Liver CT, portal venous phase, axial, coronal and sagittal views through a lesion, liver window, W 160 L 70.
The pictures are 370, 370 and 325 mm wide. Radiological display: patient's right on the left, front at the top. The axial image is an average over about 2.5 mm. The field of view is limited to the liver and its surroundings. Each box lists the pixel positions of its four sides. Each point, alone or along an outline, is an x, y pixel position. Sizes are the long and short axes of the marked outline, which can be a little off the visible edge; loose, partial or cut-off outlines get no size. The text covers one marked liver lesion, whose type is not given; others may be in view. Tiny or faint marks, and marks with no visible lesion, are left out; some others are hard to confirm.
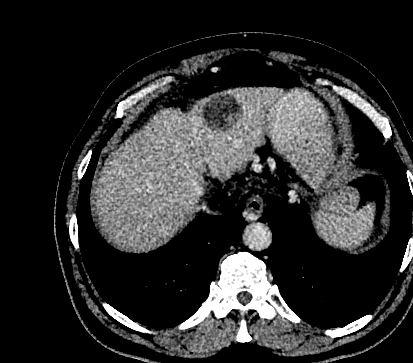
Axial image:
There is a rounded hypoattenuating lesion in the liver, measuring about 36 x 34 mm. It measures about 30 HU against about 85 HU in the liver around it. Outline: (223, 94) (227, 94) (233, 97) (240, 105) (242, 112) (238, 120) (231, 128) (225, 131) (218, 131) (212, 129) (206, 124) (202, 111) (204, 105) (209, 99) (214, 96).
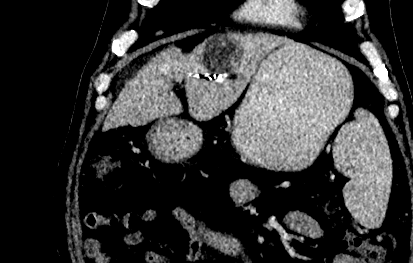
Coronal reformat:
39 x 35 mm. Its outline runs through (218, 35) (226, 35) (233, 37) (239, 42) (239, 44) (242, 47) (242, 53) (237, 65) (233, 70) (228, 72) (223, 73) (211, 72) (207, 70) (202, 63) (202, 54) (206, 41) (210, 37).
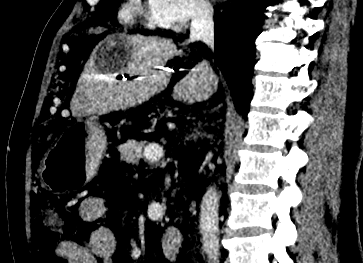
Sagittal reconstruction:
40 x 32 mm. Its outline runs through (112, 35) (122, 35) (125, 36) (129, 40) (132, 46) (131, 58) (126, 67) (118, 72) (113, 73) (100, 72) (95, 67) (94, 54) (97, 47) (102, 41).
Summary: The lesion has a longest axial diameter of 36 mm over all slices, spans 35 mm from top to bottom and holds about 24 mL.